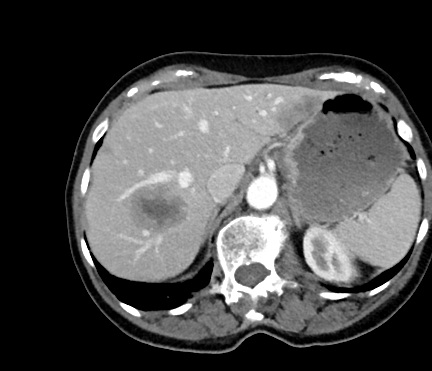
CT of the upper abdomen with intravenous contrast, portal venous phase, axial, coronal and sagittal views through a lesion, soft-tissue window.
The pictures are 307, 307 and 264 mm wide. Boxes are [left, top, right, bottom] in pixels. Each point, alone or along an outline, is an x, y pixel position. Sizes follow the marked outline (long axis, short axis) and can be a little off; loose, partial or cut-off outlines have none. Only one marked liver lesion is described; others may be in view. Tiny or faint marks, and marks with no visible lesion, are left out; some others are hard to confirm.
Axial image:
A hypoattenuating mass lesion is seen in the right lobe; it measures about 42 by 35 mm on this slice. Its attenuation is about 70 HU; the adjacent liver is about 115 HU. It is partially enhancing, ranging from about 25 to 95 HU. Its outline runs through 156,184 165,184 169,186 185,203 184,219 180,223 160,231 145,229 138,226 132,218 129,202 131,195 136,190.
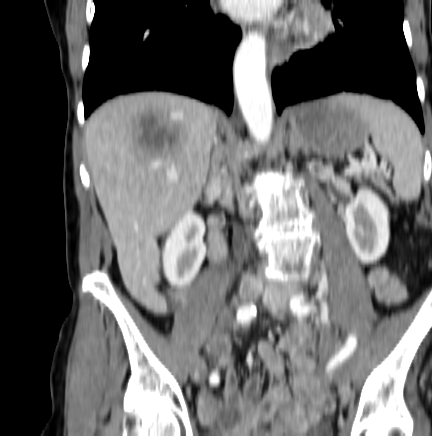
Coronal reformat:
41 by 36 mm. Its outline runs through 148,109 162,109 163,113 169,113 172,120 183,123 185,140 177,154 169,154 168,157 143,157 142,154 136,154 131,147 132,120 138,113 147,113.
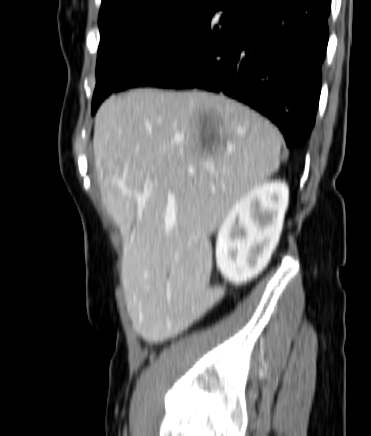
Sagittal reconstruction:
Location on the image: (207, 136).
IMPRESSION: Hypoattenuating mass lesion in the right lobe.